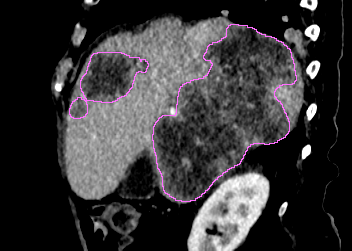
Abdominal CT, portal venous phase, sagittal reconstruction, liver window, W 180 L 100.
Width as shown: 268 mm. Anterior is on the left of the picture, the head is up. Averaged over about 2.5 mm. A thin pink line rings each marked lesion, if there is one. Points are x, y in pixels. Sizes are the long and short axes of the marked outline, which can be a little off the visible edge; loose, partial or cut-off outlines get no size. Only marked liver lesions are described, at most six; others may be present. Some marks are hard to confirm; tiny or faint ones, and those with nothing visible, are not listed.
Findings: This plane shows three marked areas, which belong to two liver lesions. (1a) Lobulated hypoattenuating part in the right hepatic lobe, abutting the liver capsule, 144 by 80 mm overall, at (218, 117). (1b) 54 by 39 mm hypoattenuating part mainly in the right lobe, at (110, 75). (2) Hypoattenuating lesion, 16 by 13 mm, in the right lobe, anteriorly, at (78, 109). Part 1a's attenuation is about 50 HU; the adjacent liver is about 110 HU. It enhances only in part, measuring from about 25 to 85 HU. It could be a cluster of lesions or two adjacent lesions that have merged.
Summary: Multiple liver lesions in the right lobe, up to 14.4 cm here. All are hypoattenuating to the liver.